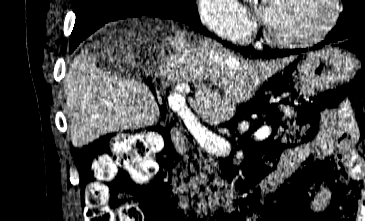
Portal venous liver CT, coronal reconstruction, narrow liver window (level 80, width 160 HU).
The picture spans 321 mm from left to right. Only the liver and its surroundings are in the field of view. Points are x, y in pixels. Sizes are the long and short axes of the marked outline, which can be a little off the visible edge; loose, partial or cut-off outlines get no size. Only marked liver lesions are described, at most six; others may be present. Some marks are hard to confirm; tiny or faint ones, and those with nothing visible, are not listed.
{"findings": "Two marked liver lesions are seen on this plane. (1) Hypoattenuating, poorly enhancing lesion, 81 x 54 mm, in the right lobe, at (135, 47). (2) Poorly enhancing, hypoattenuating lesion, in the liver, subcapsular, at (193, 39).", "appearance": "Lesion 1's attenuation is about 45 HU; the adjacent liver is about 95 HU.", "impression": "Two liver lesions, the largest 8.1 cm on this plane."}